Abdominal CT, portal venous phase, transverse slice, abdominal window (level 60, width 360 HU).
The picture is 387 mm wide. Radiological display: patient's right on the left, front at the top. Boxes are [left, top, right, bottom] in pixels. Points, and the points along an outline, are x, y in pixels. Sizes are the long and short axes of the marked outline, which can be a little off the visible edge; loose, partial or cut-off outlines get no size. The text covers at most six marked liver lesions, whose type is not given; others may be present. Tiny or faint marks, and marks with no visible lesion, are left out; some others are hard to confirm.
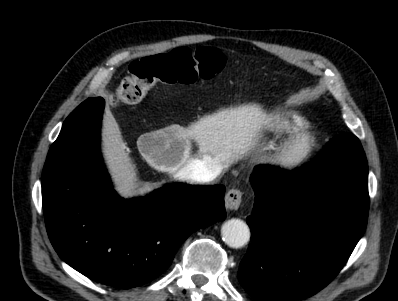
This slice shows a hypoattenuating, poorly enhancing lesion in the liver, abutting the liver capsule, about 47 x 37 mm. It measures about 55 HU against about 130 HU in the liver around it. Outline: 168,129 177,130 179,136 184,141 185,150 181,160 175,165 172,166 156,165 140,151 138,141 140,137 145,134 162,132.